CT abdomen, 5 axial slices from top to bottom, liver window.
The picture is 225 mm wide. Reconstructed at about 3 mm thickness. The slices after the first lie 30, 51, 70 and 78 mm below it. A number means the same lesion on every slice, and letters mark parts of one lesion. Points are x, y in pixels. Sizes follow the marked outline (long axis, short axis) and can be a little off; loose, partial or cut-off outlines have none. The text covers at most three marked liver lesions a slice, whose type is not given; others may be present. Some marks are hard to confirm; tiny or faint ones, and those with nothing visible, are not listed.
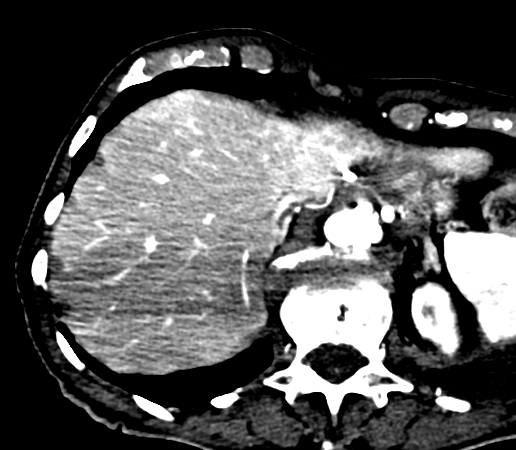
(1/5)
No focal liver lesion is marked on this slice.
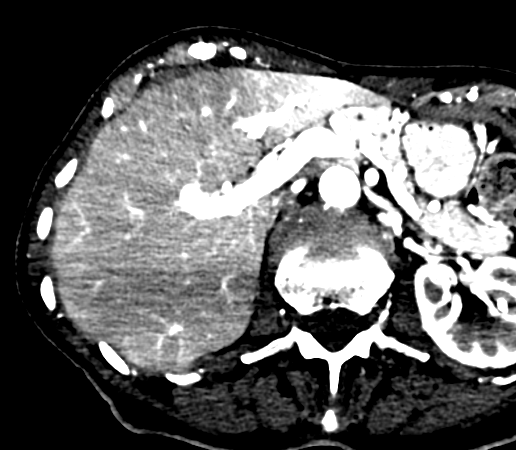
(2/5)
No liver lesion is outlined on this slice.
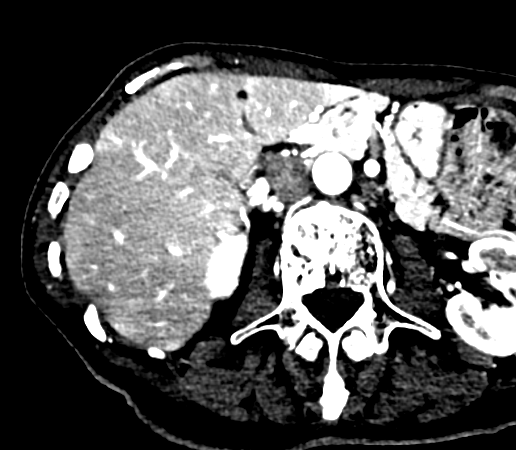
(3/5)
(1) A hypoattenuating focal lesion is seen in the liver; it measures about 0.5 cm on this slice. It is too small to characterize. It lies at (241, 94).
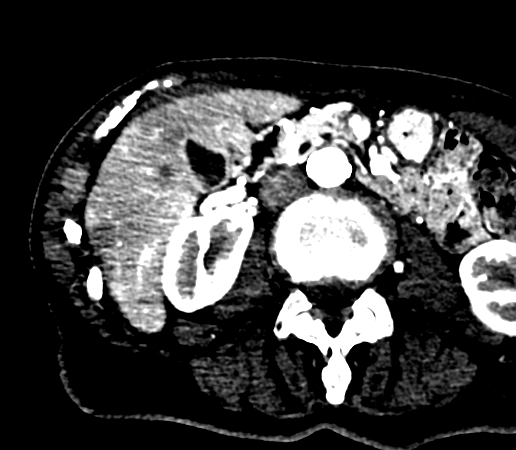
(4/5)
(2) A hypoattenuating lesion is seen in the right lobe. This slice passes near its upper end. Position: (165, 171).
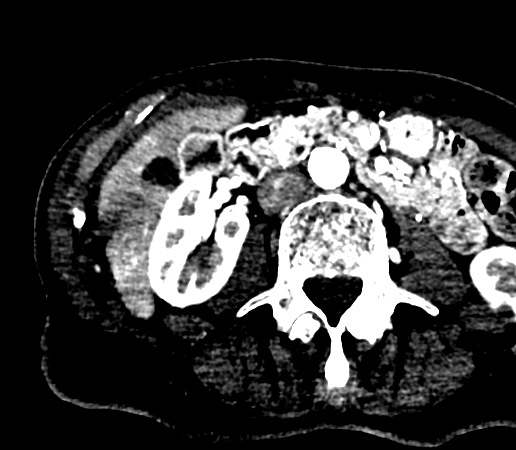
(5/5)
(2) Hypoattenuating lesion in the right liver lobe, about 1.6 x 1.3 cm. It is well circumscribed.
Summary: Two liver lesions are marked in the scan. The largest spans 16 mm transverse, 12 mm anteroposterior and 15 mm craniocaudal, volume about 1.5 mL.